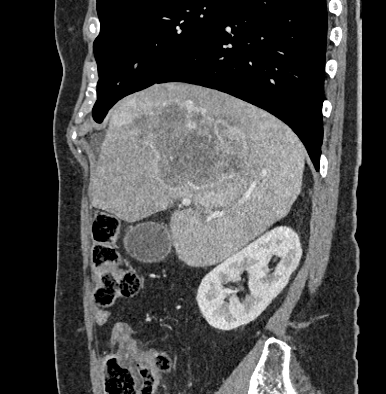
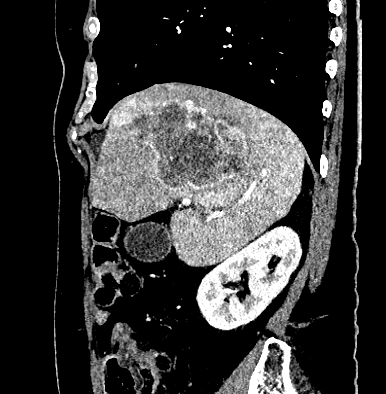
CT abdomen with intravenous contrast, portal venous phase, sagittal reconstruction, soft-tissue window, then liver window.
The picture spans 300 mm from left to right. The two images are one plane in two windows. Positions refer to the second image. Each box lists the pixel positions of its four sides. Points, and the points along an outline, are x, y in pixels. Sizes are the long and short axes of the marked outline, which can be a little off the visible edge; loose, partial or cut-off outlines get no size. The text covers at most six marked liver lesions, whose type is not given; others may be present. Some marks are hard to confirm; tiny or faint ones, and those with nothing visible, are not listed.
There is a large lobulated hypoattenuating lesion mostly in the right hepatic lobe. Its attenuation is about 50 HU; the adjacent liver is about 80 HU. It enhances only in part, measuring from about 20 to 95 HU. It may consist of adjoining lesions. Location on the image: (193, 151).